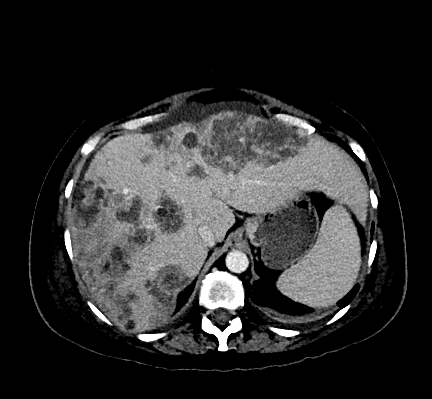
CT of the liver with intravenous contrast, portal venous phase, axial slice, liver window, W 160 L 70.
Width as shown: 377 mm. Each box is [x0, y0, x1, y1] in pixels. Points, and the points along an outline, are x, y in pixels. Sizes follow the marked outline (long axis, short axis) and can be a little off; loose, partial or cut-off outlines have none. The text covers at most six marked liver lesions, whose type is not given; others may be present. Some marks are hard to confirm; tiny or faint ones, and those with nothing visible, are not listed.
This slice shows six marked areas, which belong to two liver lesions. (1a) Large hypoattenuating part, in the right lobe, at (103, 268). (1b) Large hypoattenuating, poorly enhancing part, mostly in the left hepatic lobe, at (234, 138). (2) Poorly enhancing, hypoattenuating lesion, 44 x 32 mm, mostly in the right hepatic lobe, subcapsular, within [145, 265, 190, 313]. (1c) 33 x 28 mm hypoattenuating, poorly enhancing part in the liver, within [153, 196, 184, 233]. (1d) 15 x 10 mm hypoattenuating, poorly enhancing part in the left lobe, within [189, 165, 205, 177]. (1e) 9 x 7 mm hypoattenuating part in the liver, within [141, 155, 150, 163]. Part 1a is hypoattenuating to the liver parenchyma by about 25 HU (50 versus 75 HU). It could be a cluster of lesions or two adjacent lesions that have merged.